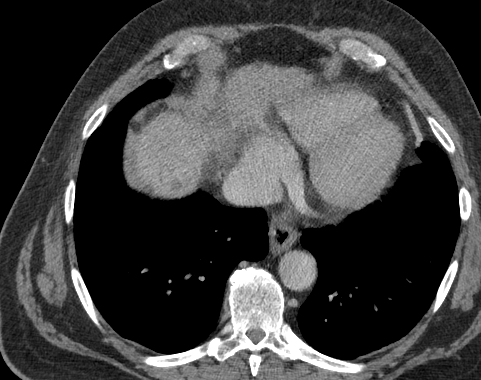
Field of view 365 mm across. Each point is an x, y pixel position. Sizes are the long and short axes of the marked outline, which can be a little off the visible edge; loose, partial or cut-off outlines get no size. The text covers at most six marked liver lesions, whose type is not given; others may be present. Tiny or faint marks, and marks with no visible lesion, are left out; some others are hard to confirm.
Portal venous liver CT, axial slice, abdominal window (level 40, width 400 HU).
{"findings": "Hypoattenuating lesion in the liver, about 0.9 cm. At this size it is too small to characterize.", "position": "It lies at (175, 184).", "impression": "Hypoattenuating lesion in the liver, 9 mm on this slice."}